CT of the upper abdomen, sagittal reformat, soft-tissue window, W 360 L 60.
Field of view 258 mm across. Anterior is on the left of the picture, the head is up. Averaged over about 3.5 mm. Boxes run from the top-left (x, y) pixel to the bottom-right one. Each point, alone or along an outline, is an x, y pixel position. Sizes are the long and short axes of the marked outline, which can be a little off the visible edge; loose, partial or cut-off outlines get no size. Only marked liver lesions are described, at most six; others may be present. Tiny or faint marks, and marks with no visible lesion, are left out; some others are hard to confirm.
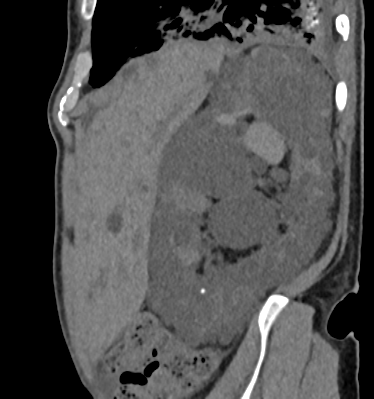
Three focal liver lesions are marked on this plane. (1) 15 x 12 mm hypoattenuating lesion in the right liver lobe, within (106, 212) to (122, 233). (2) Hypoattenuating lesion in the right liver lobe, at (151, 62). This plane passes near its edge. (3) 6 x 4 mm hypoattenuating focal lesion in the right lobe, within (206, 73) to (211, 80). Lesion 3 is too small to characterize. Lesion 1 measures about 5 HU against about 60 HU in the liver around it.